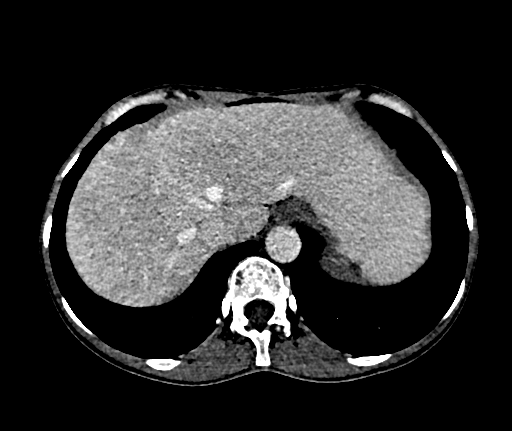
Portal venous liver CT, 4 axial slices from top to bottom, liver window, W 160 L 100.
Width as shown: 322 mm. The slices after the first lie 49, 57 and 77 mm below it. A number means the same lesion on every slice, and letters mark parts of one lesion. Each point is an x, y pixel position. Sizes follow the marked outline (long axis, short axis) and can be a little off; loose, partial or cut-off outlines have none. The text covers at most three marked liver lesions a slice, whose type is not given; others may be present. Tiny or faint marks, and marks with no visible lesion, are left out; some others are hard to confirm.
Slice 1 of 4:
No focal liver lesion is marked on this slice.
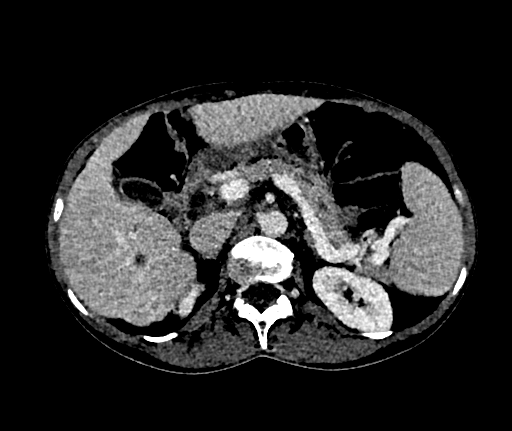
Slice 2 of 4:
(1) Hypoattenuating lesion in the right hepatic lobe. It is larger on the slices below. Location on the image: (139, 259).
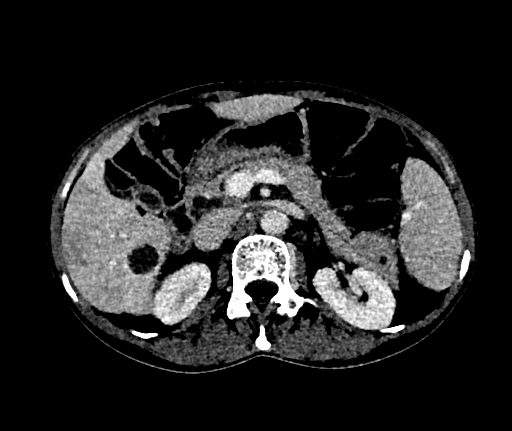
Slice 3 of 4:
(1) Round hypoattenuating lesion in the right liver lobe, about 20 x 18 mm. It is hypoattenuating to the liver parenchyma by about 90 HU (25 versus 115 HU). Its margin is well defined.
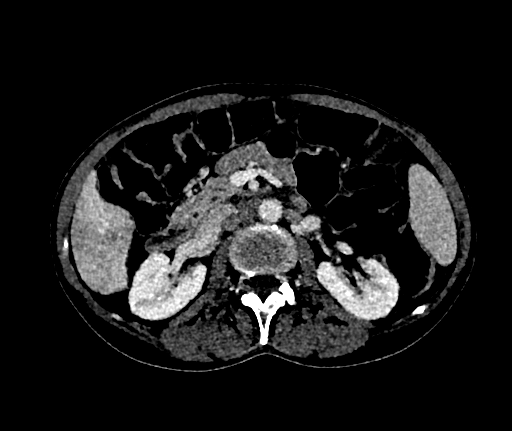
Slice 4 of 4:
(2) This slice shows a hypoattenuating lesion in the right lobe, about 5 mm. At this size it is too small to characterize. It lies at (113, 235).
Impression: These slices show two marked liver lesions in the right lobe. The largest spans 18 mm transverse, 19 mm anteroposterior and 17 mm craniocaudal, volume about 3 mL.